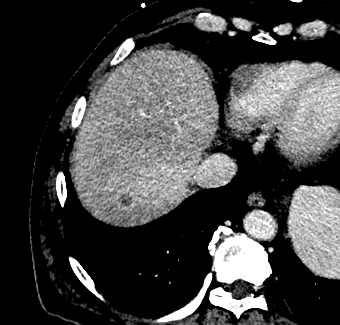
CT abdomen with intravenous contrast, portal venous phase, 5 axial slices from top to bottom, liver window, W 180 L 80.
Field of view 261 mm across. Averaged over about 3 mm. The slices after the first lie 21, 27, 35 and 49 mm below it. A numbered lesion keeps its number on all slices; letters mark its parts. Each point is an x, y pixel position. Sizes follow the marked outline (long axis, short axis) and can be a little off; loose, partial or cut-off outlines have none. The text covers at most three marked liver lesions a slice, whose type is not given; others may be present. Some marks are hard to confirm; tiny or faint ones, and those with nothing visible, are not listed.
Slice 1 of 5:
(1) This slice shows a rounded hypoattenuating, poorly enhancing focal lesion in the right hepatic lobe, about 10 x 9 mm. It is hypoattenuating to the liver parenchyma by about 35 HU (55 versus 90 HU). Position: (126, 200).
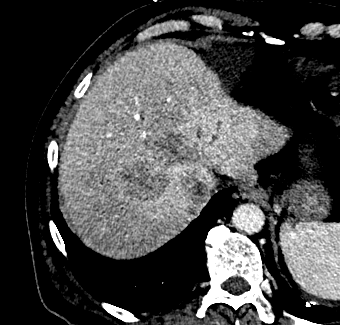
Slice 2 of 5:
Three marked liver lesions are seen on this slice. (2) 35 x 28 mm hypoattenuating mass lesion mainly in the right lobe, at (140, 181). (3) Hypoattenuating lesion, in the liver, at (172, 146). It is larger on the slices below. (4) 22 x 16 mm ovoid hypoattenuating lesion in the liver, at (197, 191). Lesion 2 measures about 75 HU against about 100 HU in the liver around it.
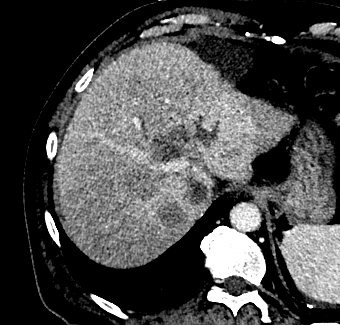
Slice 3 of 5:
There are at least four marked areas on this slice; they are parts of at least three liver lesions. (3a) Hypoattenuating part in the liver, at (180, 142). It is larger on the slices below. (2) Hypoattenuating lesion, mostly in the right hepatic lobe, at (142, 182). (3b) Hypoattenuating part mainly in the right lobe, at (172, 214). It is larger on the slices below. Part 3a is hypoattenuating to the liver parenchyma by about 40 HU (60 versus 100 HU). It enhances only in part, measuring from about 30 to 90 HU.
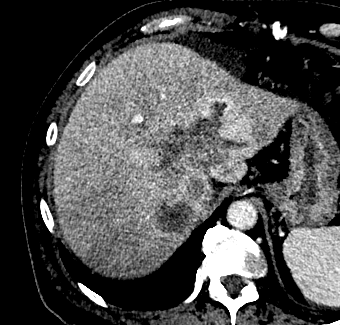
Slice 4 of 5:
This slice shows four marked areas, which belong to three liver lesions. (3a) Large hypoattenuating part in the liver, at (201, 144). (3b) Poorly enhancing, hypoattenuating part, 32 x 27 mm, mainly in the right lobe, at (176, 216). (4) Rounded hypoattenuating lesion, 16 x 14 mm, in the liver, at (196, 189). Part 3a measures about 65 HU against about 105 HU in the liver around it. It enhances only in part, measuring from about 30 to 95 HU.
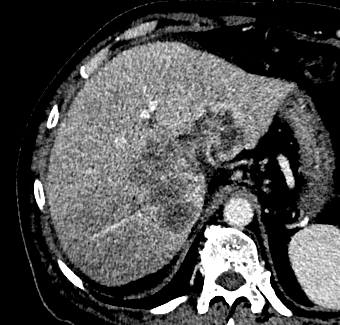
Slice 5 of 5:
(3) A lobulated hypoattenuating mass is seen in the liver; it measures about 102 x 60 mm overall on this slice. It is hypoattenuating to the liver parenchyma by about 35 HU (60 versus 95 HU). It enhances only in part, measuring from about 25 to 95 HU.
Summary: These slices show five marked liver lesions in both lobes.